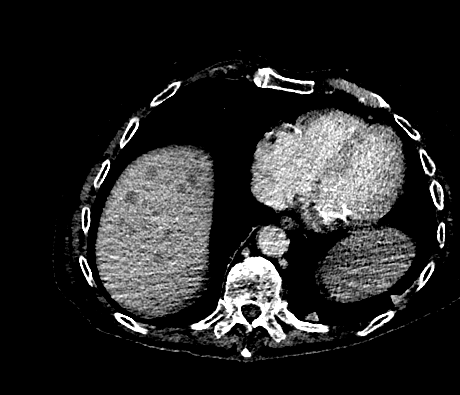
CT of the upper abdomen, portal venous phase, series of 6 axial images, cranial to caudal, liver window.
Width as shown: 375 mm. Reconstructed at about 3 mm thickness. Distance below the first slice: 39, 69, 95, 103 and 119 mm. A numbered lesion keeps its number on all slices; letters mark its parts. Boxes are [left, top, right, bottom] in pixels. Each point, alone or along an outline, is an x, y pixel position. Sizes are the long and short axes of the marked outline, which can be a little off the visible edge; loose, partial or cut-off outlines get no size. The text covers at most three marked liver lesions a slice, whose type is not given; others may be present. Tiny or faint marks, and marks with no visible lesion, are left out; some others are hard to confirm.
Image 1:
There are four marked areas on this slice; they are parts of three liver lesions. (1) Hypoattenuating lesion, 10 x 10 mm, in the right liver lobe, within [125, 192, 137, 203]. (2a) Hypoattenuating part, in the liver, at (193, 178). (3) Hypoattenuating focal lesion, 9 mm, in the right liver lobe, within [146, 167, 156, 177]. Lesion 1 is hypoattenuating to the liver parenchyma by about 35 HU (70 versus 105 HU).
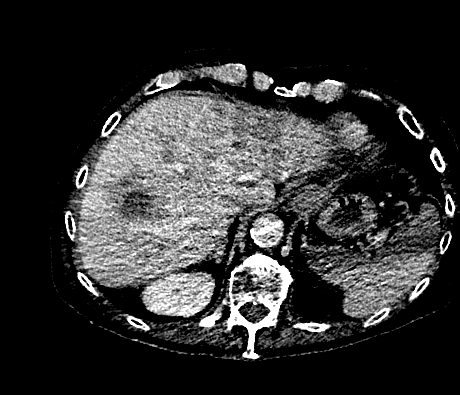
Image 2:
There are three marked areas on this slice; they are parts of two liver lesions. (4) Large hypoattenuating lesion, in the left hepatic lobe, at (256, 133). (5a) Poorly enhancing, hypoattenuating part in the right liver lobe, at (131, 202). It is larger on the slices below. (5b) Hypoattenuating part, in the liver, at (168, 157). This slice passes near its upper end. Lesion 4's attenuation is about 85 HU; the adjacent liver is about 105 HU. It could be a cluster of lesions or two adjacent lesions that have merged.
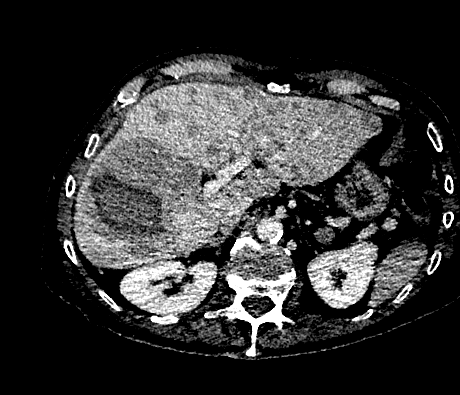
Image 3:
At least five marked liver lesions are seen on this slice. (5) Hypoattenuating mass, 99 x 88 mm, mostly in the right hepatic lobe, within [83, 138, 200, 253]. (6) Hypoattenuating lesion, in the liver, at (161, 116). (7) Round hypoattenuating focal lesion, 10 x 8 mm, in the liver, within [207, 145, 218, 155]. Lesion 5 is hypoattenuating to the liver parenchyma by about 35 HU (75 versus 110 HU). It shows heterogeneous contrast enhancement, from about 40 to 105 HU.
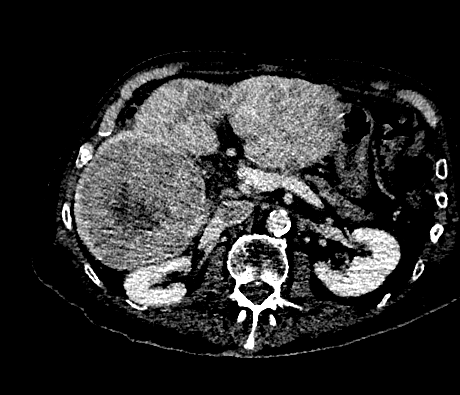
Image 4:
Four marked liver lesions are seen on this slice. (5) Rounded slightly hypoattenuating mass lesion, 105 x 100 mm, mainly in the right lobe, within [81, 137, 202, 257]. (8) Lobulated hypoattenuating mass, in the liver, at (206, 101). (9) Hypoattenuating lesion in the left lobe, at (322, 119). Lesion 5 is hypoattenuating to the liver parenchyma by about 15 HU (85 versus 100 HU). It enhances unevenly, from about 45 to 110 HU.
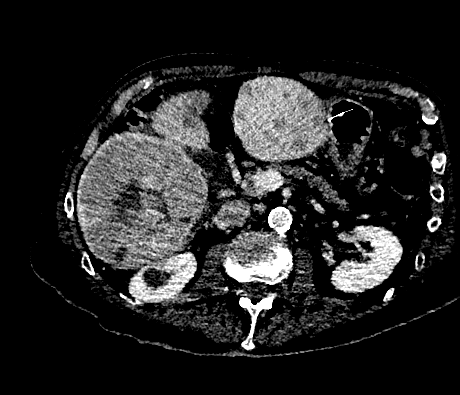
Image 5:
At least three marked liver lesions are seen on this slice. (5) 109 x 102 mm hypoattenuating lesion mainly in the right lobe, within [81, 133, 201, 260]. (8) Hypoattenuating mass lesion, 32 x 14 mm, in the liver, within [182, 94, 208, 128]. (10) Hypoattenuating lesion, in the left lobe, at (278, 123). Lesion 5 is hypoattenuating to the liver parenchyma by about 25 HU (85 versus 110 HU). It enhances unevenly, from about 40 to 115 HU.
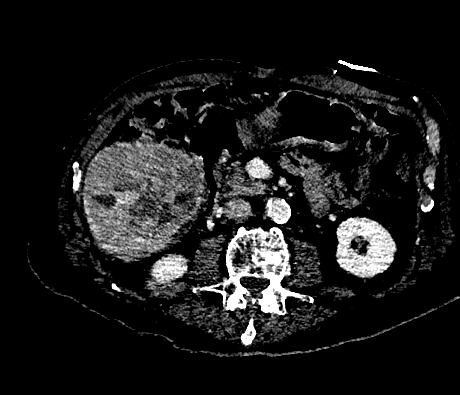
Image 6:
(5) A round mass is seen mostly in the right hepatic lobe, abutting the liver capsule; it measures about 102 x 93 mm on this slice. It is partially enhancing, ranging from about 35 to 105 HU. Position: [86, 142, 204, 254].
Summary: More than 15 liver lesions are marked in the scan in both lobes.